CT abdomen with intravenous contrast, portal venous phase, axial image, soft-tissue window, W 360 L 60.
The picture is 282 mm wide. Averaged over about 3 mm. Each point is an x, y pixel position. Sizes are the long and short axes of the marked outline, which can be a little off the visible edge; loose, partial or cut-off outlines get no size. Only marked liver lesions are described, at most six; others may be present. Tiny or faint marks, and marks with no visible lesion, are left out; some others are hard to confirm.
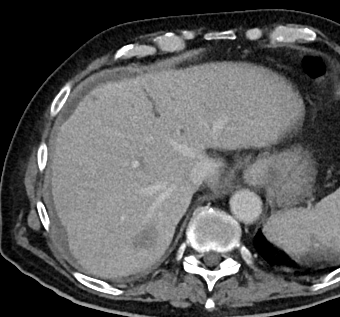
{"findings": "Two focal liver lesions are marked on this slice. (1) Oval hypoattenuating focal lesion, 24 by 18 mm, in the right lobe, toward the back, at (147, 239). (2) Hypoattenuating lesion in the right liver lobe, anteriorly, at (94, 97). It is larger on the slices below.", "appearance": "Lesion 1 is hypoattenuating to the liver parenchyma by about 35 HU (60 versus 95 HU).", "impression": "Multiple liver lesions in the right lobe, up to 2.4 cm here."}